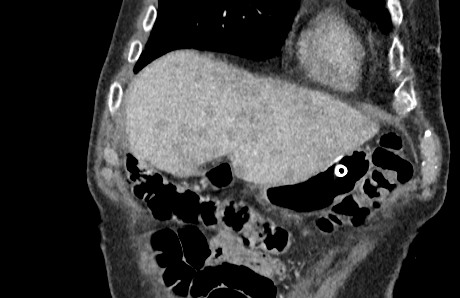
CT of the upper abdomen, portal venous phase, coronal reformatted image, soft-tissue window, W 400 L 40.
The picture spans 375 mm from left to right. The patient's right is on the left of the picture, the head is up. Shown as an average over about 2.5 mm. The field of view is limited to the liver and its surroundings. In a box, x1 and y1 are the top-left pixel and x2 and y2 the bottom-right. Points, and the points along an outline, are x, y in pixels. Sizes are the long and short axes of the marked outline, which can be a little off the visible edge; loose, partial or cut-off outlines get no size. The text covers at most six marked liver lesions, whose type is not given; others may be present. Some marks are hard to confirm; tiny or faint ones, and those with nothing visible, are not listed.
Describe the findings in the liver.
There are at least eight marked areas on this plane; they are parts of at least seven liver lesions. (1a) Large hypoattenuating part in the left lobe, at (255, 115). (2) Lobulated hypoattenuating lesion in the liver, at (192, 147). (3) 12 x 10 mm hypoattenuating focal lesion in the left liver lobe, abutting the liver capsule, outline 238,165 247,168 245,176 239,176 235,172 235,167. (1b) 12 x 8 mm hypoattenuating part in the left lobe, outline 307,109 311,109 312,111 316,112 317,118 314,119 313,121 311,119 308,119 305,116 305,111. (4) Hypoattenuating lesion, 12 x 9 mm, in the liver, outline 160,119 166,120 168,123 166,128 158,129 155,127 155,123. (5) 8 mm hypoattenuating focal lesion in the left hepatic lobe, outline 287,171 291,171 293,173 293,176 291,178 286,178 284,176.
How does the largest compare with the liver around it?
Part 1a measures about 90 HU against about 110 HU in the liver around it. It may consist of adjoining lesions.